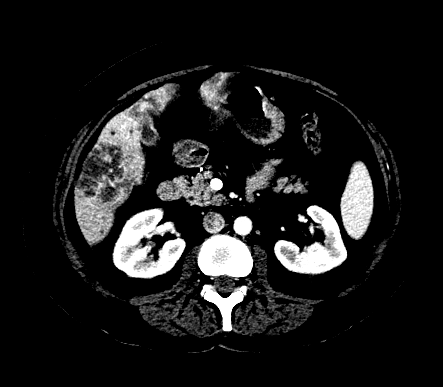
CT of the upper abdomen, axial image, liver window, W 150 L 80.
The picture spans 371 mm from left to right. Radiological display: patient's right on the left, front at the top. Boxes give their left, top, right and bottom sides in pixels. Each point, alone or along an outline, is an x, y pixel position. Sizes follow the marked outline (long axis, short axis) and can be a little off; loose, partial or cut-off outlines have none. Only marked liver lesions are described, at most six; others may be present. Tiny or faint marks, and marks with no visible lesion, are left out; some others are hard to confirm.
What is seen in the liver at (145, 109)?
Hypoattenuating lesion in the liver. It is hypoattenuating to the liver parenchyma by about 30 HU (80 versus 110 HU). Its attenuation is heterogeneous, from about 50 to 135 HU.
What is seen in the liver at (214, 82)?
Hypoattenuating focal lesion in the left hepatic lobe, abutting the liver capsule. It is hypoattenuating to the liver parenchyma by about 45 HU (65 versus 110 HU).
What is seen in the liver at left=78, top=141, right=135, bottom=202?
Round hypoattenuating mass lesion in the right liver lobe, abutting the liver capsule, about 5.3 x 4.7 cm. It is hypoattenuating to the liver parenchyma by about 55 HU (50 versus 105 HU). It is heterogeneous, ranging from about 20 to 105 HU.